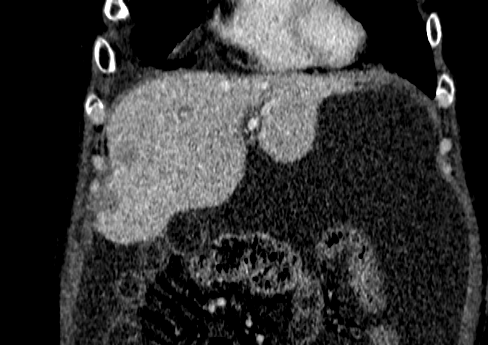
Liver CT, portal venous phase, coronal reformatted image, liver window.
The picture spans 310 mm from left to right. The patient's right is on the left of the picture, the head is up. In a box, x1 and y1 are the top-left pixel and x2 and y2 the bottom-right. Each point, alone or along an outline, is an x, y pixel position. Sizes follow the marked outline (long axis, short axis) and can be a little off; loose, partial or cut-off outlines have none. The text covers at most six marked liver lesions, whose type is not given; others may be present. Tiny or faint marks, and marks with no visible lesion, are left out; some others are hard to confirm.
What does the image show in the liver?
This plane shows two marked liver lesions. (1) Hypoattenuating lesion in the right liver lobe, at (109, 201). (2) 1.3 x 1.2 cm round hypoattenuating lesion in the right lobe, within x1=119 y1=143 x2=137 y2=163.
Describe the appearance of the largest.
Lesion 1 is hypoattenuating to the liver parenchyma by about 30 HU (75 versus 105 HU).